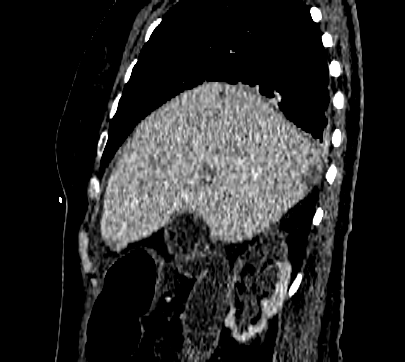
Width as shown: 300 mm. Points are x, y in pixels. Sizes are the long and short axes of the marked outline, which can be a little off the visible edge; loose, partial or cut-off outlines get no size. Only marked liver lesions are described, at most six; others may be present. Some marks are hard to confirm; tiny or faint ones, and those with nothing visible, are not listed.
Portal venous abdominal CT, sagittal reformatted image, liver window.
There is a hypoattenuating, poorly enhancing lesion in the right hepatic lobe, posteriorly, measuring about 14 by 10 mm. It measures about 50 HU against about 90 HU in the liver around it. It lies at (313, 175).